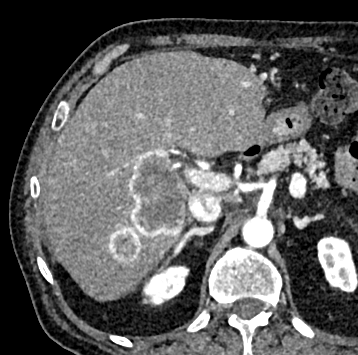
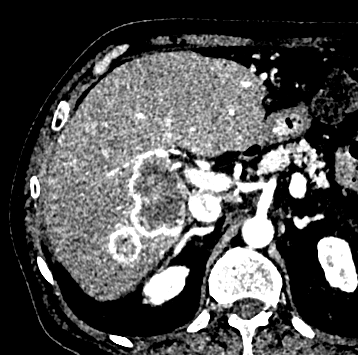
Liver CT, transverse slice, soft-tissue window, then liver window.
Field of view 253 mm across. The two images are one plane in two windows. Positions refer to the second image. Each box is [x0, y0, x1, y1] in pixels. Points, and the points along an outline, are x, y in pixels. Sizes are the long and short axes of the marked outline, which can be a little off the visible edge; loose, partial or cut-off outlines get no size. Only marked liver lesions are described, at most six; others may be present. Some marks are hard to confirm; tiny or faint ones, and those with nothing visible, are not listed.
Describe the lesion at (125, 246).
Slightly hypoattenuating lesion in the right hepatic lobe, posteriorly. It is hypoattenuating to the liver parenchyma by about 10 HU (75 versus 85 HU).
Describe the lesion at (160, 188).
Hypoattenuating mass lesion mainly in the right lobe. Its attenuation is about 50 HU; the adjacent liver is about 95 HU. It is heterogeneous, ranging from about 25 to 90 HU.